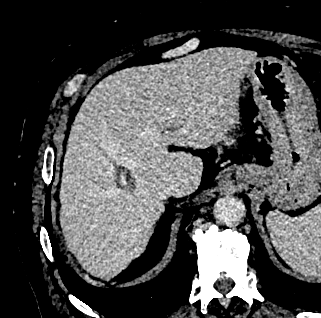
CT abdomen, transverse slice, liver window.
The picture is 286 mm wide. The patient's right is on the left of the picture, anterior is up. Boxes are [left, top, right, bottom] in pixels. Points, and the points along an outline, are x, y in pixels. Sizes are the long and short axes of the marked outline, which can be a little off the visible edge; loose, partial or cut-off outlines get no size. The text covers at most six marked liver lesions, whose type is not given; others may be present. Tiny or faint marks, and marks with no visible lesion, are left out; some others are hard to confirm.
FINDINGS: There is an oval hypoattenuating focal lesion in the right liver lobe, measuring about 25 x 16 mm. It measures about 60 HU against about 100 HU in the liver around it. Position: [115, 166, 134, 189].
Impression: Oval hypoattenuating focal lesion, 2.5 cm, in the right liver lobe.